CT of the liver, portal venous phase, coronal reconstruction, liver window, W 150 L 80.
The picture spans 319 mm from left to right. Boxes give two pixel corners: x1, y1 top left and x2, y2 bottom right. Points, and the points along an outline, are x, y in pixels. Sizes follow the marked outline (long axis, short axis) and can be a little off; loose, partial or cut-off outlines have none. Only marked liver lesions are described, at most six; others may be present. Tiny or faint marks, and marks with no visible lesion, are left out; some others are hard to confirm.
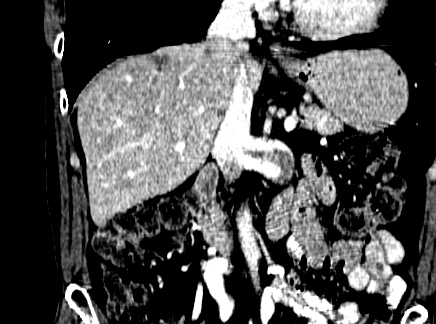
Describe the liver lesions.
This plane shows two marked liver lesions. (1) Rounded hypoattenuating, poorly enhancing lesion, 11 by 11 mm, in the right hepatic lobe, outline 157,54 165,54 168,57 167,65 159,68 154,60 154,57. (2) 6 mm hypoattenuating lesion in the liver, outline 206,48 210,49 209,55 205,55 204,51. At this size, lesion 2 is too small to characterize.
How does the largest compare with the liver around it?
Lesion 1 measures about 55 HU against about 100 HU in the liver around it.